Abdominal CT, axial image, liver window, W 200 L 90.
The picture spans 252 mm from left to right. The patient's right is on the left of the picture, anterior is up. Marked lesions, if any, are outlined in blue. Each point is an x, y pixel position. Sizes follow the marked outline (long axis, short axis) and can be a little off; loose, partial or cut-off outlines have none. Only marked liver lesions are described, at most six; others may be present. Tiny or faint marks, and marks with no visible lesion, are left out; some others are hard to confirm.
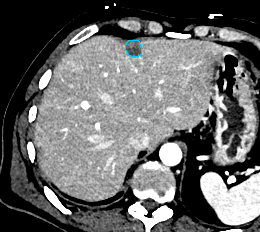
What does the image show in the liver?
A rounded hypoattenuating focal lesion is seen in the left hepatic lobe; it measures about 16 x 14 mm on this slice.
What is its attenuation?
Its attenuation is about 60 HU; the adjacent liver is about 125 HU. It is well circumscribed.